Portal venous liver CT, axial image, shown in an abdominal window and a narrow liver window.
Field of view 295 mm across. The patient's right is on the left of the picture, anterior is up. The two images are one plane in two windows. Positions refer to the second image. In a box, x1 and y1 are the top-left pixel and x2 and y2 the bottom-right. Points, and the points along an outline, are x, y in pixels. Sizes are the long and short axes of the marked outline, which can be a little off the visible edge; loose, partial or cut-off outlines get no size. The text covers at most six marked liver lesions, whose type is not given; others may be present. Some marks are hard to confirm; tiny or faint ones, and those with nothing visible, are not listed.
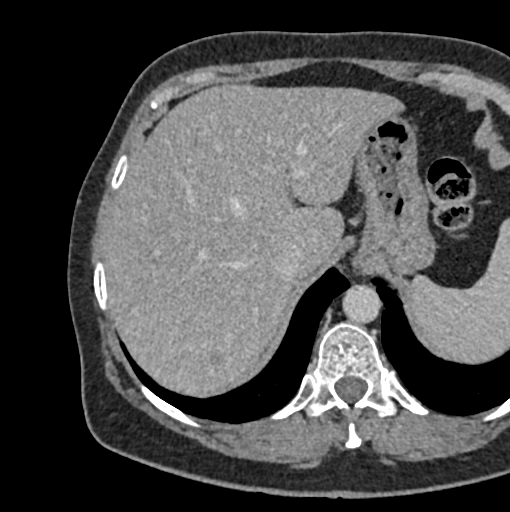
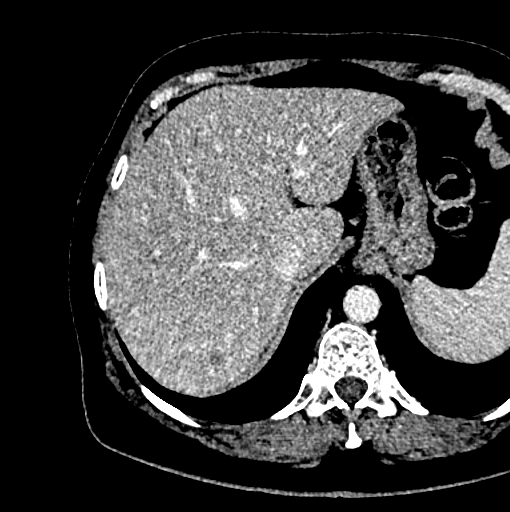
Description: At least two marked liver lesions are seen on this slice. (1) Hypoattenuating lesion, 8 mm, in the right hepatic lobe, outline 212,353 218,353 222,356 222,362 220,364 210,362 210,355. (2) Hypoattenuating focal lesion, in the liver, at (195, 143).
Summary: Multiple liver lesions, up to 8 mm here.